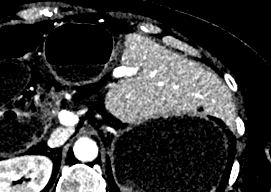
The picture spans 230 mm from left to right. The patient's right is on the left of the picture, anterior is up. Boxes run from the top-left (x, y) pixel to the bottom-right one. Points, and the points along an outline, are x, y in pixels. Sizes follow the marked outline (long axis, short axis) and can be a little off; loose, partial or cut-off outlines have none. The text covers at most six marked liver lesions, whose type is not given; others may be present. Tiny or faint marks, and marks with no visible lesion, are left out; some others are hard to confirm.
CT of the upper abdomen, axial slice, liver window.
- Findings: A hypoattenuating lesion is seen in the liver; it measures about 6 mm on this slice.
- Position: (197, 106) to (203, 111).
- Impression: Hypoattenuating lesion in the liver, up to 6 mm here.